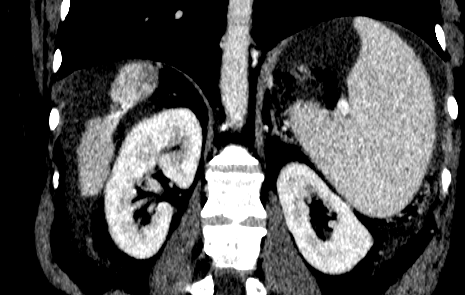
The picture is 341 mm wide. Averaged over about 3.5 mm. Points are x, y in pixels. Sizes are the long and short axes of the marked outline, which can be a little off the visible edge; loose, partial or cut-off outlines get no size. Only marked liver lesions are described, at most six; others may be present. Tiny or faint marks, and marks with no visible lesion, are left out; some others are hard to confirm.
Portal venous abdominal CT, coronal reconstruction, narrow liver window (level 80, width 160 HU).
This plane shows two marked areas that join into one lesion outside it. (1a) Part in the right liver lobe, at (127, 92). (1b) Part, in the right hepatic lobe, at (130, 69). Part 1a shows heterogeneous contrast enhancement, from about 75 to 135 HU.